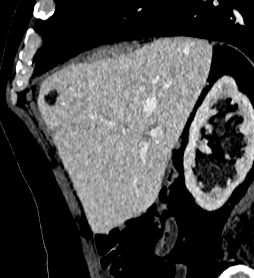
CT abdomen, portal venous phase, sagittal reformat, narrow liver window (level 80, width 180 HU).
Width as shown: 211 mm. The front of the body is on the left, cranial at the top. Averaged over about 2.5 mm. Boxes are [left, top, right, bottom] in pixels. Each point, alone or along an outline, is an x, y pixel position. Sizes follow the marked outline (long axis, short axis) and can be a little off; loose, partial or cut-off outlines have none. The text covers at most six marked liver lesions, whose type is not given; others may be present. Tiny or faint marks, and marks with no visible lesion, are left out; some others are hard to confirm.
{"findings": "Ovoid hypoattenuating focal lesion in the liver, about 14 x 10 mm.", "appearance": "It measures about 0 HU against about 100 HU in the liver around it. It is well circumscribed.", "position": "[45, 89, 57, 105].", "impression": "Ovoid hypoattenuating focal lesion, 1.4 cm, in the liver."}